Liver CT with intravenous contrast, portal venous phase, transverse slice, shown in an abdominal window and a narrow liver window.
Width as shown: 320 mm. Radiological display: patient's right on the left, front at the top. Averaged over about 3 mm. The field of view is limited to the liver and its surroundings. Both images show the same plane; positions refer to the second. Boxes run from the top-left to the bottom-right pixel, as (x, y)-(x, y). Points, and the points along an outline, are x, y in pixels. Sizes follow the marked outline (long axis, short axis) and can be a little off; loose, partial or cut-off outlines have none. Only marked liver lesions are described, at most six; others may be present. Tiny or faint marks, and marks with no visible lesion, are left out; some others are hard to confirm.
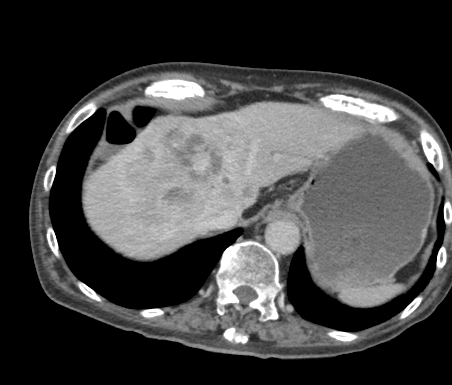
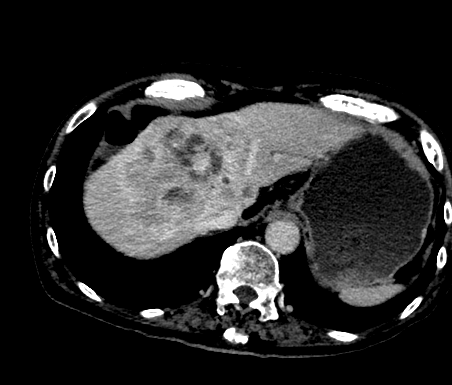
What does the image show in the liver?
This slice shows two marked liver lesions. (1) Large lobulated slightly hypoattenuating lesion in the liver, at (174, 178). (2) Hypoattenuating lesion, in the liver, at (246, 192). It is larger on the slices below.
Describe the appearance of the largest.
Lesion 1's attenuation is about 100 HU; the adjacent liver is about 115 HU. It enhances unevenly, from about 50 to 125 HU. Its outline is notched, as when neighboring lesions touch.